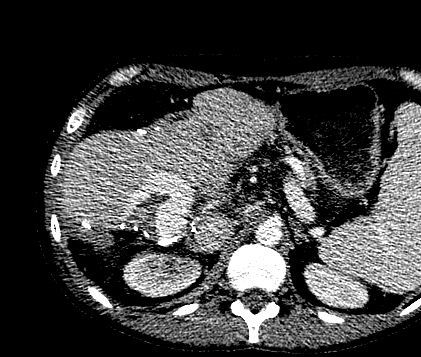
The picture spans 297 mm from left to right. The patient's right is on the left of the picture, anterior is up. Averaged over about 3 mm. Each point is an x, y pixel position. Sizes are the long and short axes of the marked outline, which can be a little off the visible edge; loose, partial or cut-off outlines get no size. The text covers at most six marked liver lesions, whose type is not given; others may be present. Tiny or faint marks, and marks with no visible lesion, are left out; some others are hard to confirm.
Portal venous liver CT, axial image, liver window.
Description: A hypoattenuating lesion is seen in the liver; it measures about 11 by 9 mm on this slice. It is hypoattenuating to the liver parenchyma by about 20 HU (70 versus 90 HU). It lies at (207, 133).
Impression: Hypoattenuating lesion, 1.1 cm, in the liver.